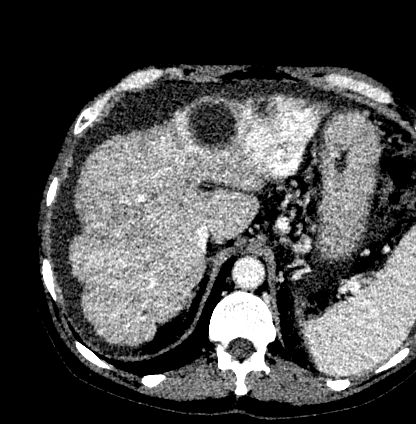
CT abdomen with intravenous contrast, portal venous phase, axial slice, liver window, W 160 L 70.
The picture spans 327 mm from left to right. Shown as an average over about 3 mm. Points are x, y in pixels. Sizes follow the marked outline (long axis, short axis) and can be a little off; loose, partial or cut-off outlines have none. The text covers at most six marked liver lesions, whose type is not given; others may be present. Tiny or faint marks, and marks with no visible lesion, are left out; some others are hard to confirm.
Two focal liver lesions are marked on this slice. (1) Rounded hypoattenuating lesion, 4.2 x 3.8 cm, in the left hepatic lobe, at (212, 125). (2) Hypoattenuating lesion, in the left hepatic lobe, at (263, 108). This slice passes near its upper end. Lesion 1's attenuation is about 20 HU; the adjacent liver is about 100 HU.